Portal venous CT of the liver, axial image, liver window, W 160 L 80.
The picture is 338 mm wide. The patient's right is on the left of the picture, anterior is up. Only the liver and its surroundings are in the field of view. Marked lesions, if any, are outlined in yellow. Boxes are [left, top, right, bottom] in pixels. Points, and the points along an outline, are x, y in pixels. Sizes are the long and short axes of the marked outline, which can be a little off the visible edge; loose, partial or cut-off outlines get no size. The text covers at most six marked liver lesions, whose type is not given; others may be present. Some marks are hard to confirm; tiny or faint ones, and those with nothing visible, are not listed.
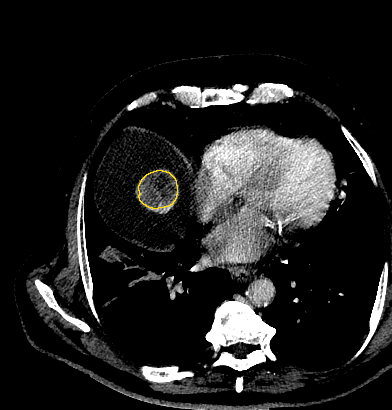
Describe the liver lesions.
A rounded hypoattenuating, poorly enhancing lesion is seen in the liver; it measures about 34 x 31 mm on this slice.
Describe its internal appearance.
It measures about 45 HU against about 85 HU in the liver around it.